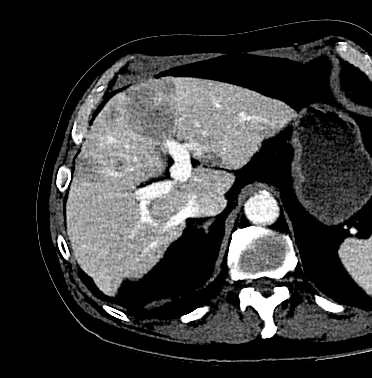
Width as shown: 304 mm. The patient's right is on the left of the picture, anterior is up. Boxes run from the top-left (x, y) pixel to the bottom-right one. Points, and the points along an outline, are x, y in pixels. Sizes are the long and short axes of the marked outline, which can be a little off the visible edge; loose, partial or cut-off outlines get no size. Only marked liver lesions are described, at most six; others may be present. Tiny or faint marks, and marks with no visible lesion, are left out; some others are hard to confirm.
CT abdomen with intravenous contrast, portal venous phase, axial slice, narrow liver window (level 90, width 180 HU).
On this image: This slice shows five marked liver lesions. (1) Hypoattenuating lesion, 51 x 43 mm, in the liver, outline 165,79 172,81 174,84 174,89 170,94 171,101 175,109 174,123 173,128 168,135 155,139 142,135 129,121 126,114 125,105 127,100 127,93 131,89 141,83 158,82. (2) 23 x 19 mm hypoattenuating lesion in the right hepatic lobe, outline 87,157 91,158 98,164 97,170 98,178 95,181 87,181 78,175 78,161 80,158. (3) 14 x 11 mm hypoattenuating lesion in the liver, outline 208,152 216,154 219,158 219,162 217,164 209,165 203,161 204,154. (4) 12 x 10 mm rounded hypoattenuating focal lesion in the right hepatic lobe, anteriorly, outline 109,108 114,108 118,112 118,115 113,119 107,118 105,115 105,111. (5) Hypoattenuating lesion, in the right hepatic lobe, at (119, 164). Lesion 1 measures about 90 HU against about 115 HU in the liver around it.
Summary: Five liver lesions, the largest 5.1 cm on this slice. All are hypoattenuating to the liver.